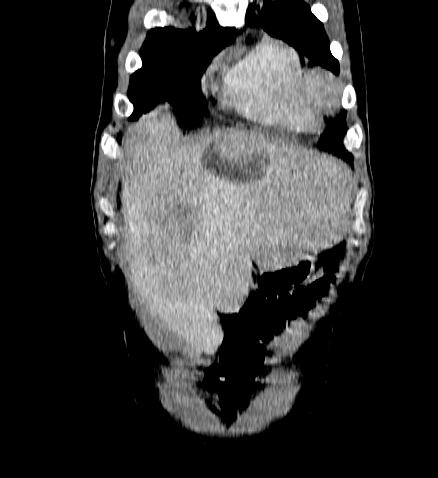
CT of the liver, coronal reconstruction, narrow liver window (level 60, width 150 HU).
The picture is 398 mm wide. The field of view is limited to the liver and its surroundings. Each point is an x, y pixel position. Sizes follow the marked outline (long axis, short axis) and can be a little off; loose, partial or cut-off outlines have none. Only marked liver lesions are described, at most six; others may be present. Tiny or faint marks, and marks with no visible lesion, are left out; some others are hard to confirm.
This plane shows at least two marked liver lesions. (1) Large lobulated hypoattenuating lesion, in the left liver lobe, at (244, 166). (2) Faintly hypoattenuating mass lesion mostly in the left hepatic lobe, at (186, 220). Lesion 1 is hypoattenuating to the liver parenchyma by about 30 HU (50 versus 80 HU). It may consist of adjoining lesions.